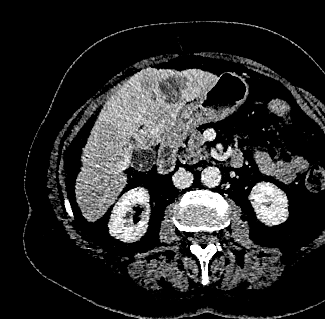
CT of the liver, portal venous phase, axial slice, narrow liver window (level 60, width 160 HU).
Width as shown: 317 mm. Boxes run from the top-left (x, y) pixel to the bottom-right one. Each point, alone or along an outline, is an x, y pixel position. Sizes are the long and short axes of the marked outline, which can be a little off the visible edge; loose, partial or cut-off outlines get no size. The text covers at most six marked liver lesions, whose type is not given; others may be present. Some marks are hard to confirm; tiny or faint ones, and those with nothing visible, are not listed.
- Findings: There are at least three marked areas on this slice; they are parts of at least two liver lesions. (1a) Hypoattenuating, poorly enhancing part, mostly in the left hepatic lobe, at (172, 88). It is larger on the slices above. (1b) Hypoattenuating part in the liver, at (147, 84). This slice passes near its lower end. (2) Hypoattenuating lesion, in the right lobe, at (132, 139). This slice passes near its lower end.
- Appearance: Part 1a measures about 40 HU against about 80 HU in the liver around it.
- Impression: Multiple liver lesions in both lobes. All are hypoattenuating to the liver.